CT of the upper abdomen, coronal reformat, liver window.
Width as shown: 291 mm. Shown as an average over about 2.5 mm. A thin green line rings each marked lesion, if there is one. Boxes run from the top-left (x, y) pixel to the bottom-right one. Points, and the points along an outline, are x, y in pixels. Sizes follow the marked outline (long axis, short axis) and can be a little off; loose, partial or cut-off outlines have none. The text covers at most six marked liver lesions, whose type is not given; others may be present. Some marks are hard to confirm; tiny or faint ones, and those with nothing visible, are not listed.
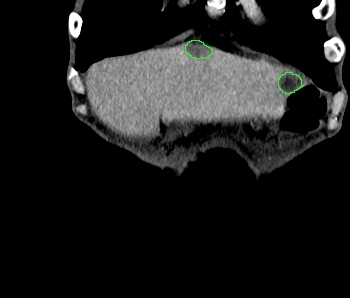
- Findings: This plane shows two marked liver lesions. (1) 18 x 17 mm round hypoattenuating focal lesion in the left lobe, subcapsular, at (288, 83). (2) Ovoid hypoattenuating lesion, 22 x 14 mm, in the left hepatic lobe, at (195, 48).
- Appearance: Lesion 1's attenuation is about 50 HU; the adjacent liver is about 95 HU.
- Impression: Multiple liver lesions in the left lobe, up to 2.2 cm here.